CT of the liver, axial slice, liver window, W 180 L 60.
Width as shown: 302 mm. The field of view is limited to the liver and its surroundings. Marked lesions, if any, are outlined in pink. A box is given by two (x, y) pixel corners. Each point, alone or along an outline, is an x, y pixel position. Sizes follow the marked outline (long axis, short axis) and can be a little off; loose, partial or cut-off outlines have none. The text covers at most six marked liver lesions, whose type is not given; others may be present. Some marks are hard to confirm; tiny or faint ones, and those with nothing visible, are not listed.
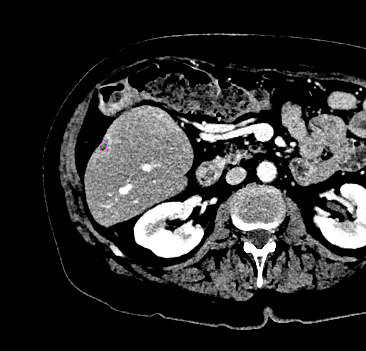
On this image: A hypoattenuating lesion is seen in the right lobe, subcapsular; it measures about 7 by 5 mm on this slice. At this size it is too small to characterize.
Summary: Hypoattenuating lesion, 7 mm, in the right lobe.